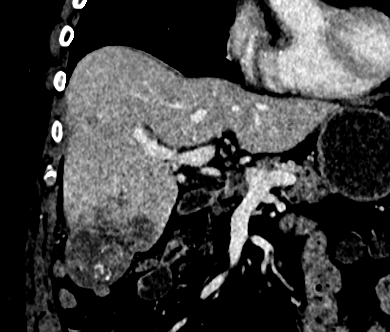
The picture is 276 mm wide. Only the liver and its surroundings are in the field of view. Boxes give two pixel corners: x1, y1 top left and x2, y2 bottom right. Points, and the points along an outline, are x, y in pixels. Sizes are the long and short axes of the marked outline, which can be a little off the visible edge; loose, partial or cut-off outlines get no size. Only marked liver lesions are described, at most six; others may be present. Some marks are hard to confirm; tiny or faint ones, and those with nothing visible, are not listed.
CT of the liver with intravenous contrast, portal venous phase, coronal reformat, narrow liver window (level 100, width 160 HU).
On this image: This plane shows two marked areas that join into one lesion outside it. (1a) Hypoattenuating part, 71 by 49 mm, in the right lobe, subcapsular, outline 98,208 108,208 110,213 117,218 145,216 154,223 156,229 156,237 149,247 134,252 126,268 116,278 109,280 101,288 78,283 67,271 65,263 65,250 74,223 82,218 91,219. (1b) 8 mm hypoattenuating part in the right lobe, outline 121,194 121,197 124,199 124,203 115,203 114,198. Part 1a is hypoattenuating to the liver parenchyma by about 40 HU (65 versus 105 HU). It enhances unevenly, from about 40 to 95 HU.